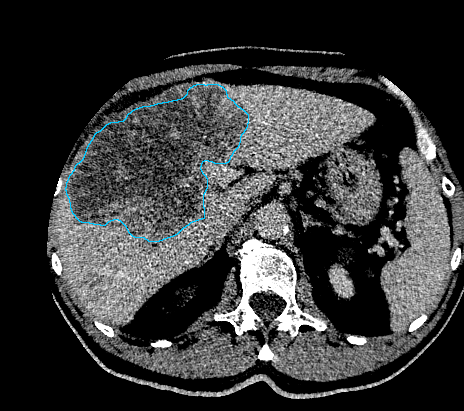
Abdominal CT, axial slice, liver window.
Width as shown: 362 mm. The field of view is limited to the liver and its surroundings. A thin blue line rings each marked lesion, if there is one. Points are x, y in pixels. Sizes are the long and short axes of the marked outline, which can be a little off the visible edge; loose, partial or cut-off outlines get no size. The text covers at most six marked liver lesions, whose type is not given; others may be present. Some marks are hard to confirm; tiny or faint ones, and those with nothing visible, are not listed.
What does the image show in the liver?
This slice shows a hypoattenuating mass lesion in the liver, about 15.6 x 10.0 cm.
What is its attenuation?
Its attenuation is about 40 HU; the adjacent liver is about 75 HU.